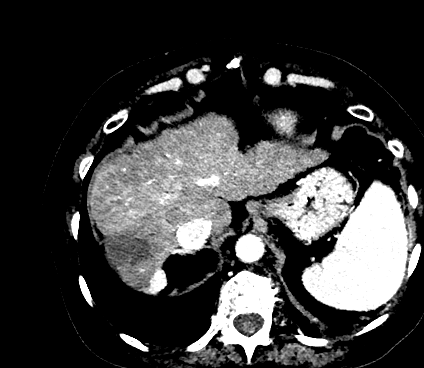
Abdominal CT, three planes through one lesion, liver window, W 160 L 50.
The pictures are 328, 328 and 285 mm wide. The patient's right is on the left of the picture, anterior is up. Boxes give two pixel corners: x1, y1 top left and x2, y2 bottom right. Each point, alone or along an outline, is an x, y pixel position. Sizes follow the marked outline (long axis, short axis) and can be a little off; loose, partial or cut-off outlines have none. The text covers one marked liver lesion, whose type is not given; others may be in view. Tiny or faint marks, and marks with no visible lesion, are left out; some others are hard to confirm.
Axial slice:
Hypoattenuating focal lesion in the liver, about 29 by 19 mm. Its attenuation is about 25 HU; the adjacent liver is about 55 HU. Location on the image: x1=112 y1=237 x2=148 y2=261.
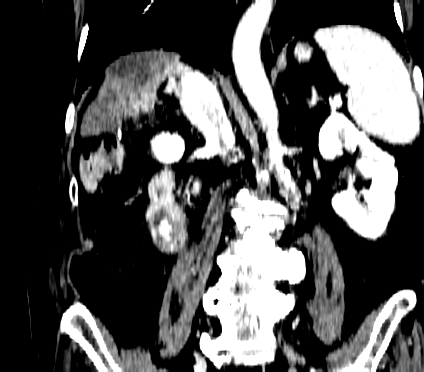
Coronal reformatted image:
Location on the image: (131, 69).
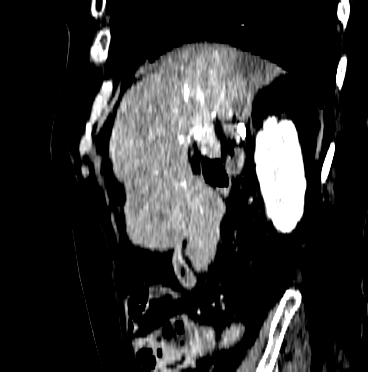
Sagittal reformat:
Position: (250, 67).
Summary: Hypoattenuating focal lesion in the liver.